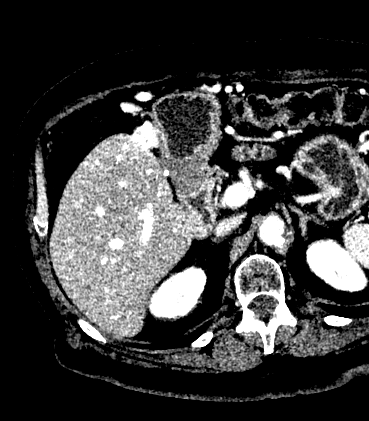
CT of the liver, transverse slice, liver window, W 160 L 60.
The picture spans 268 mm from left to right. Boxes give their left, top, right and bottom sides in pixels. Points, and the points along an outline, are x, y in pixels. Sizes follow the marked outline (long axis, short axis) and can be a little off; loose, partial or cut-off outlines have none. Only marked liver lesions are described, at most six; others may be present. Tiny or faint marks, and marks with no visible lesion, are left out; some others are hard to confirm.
- Findings: This slice shows a hyperattenuating focal lesion in the liver.
- Position: It lies at (144, 135).
- Impression: Hyperattenuating focal lesion in the liver.